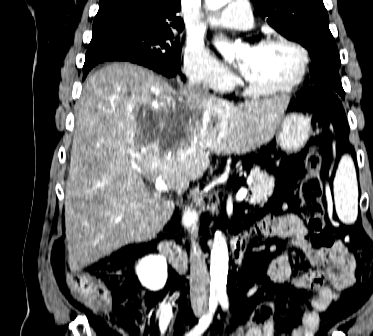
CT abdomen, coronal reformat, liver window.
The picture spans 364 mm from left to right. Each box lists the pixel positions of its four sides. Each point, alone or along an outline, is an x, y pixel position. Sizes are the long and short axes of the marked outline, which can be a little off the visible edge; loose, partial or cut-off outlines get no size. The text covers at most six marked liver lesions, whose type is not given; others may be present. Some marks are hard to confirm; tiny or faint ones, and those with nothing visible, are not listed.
This plane shows two marked areas that join into one lesion outside it. (1a) Large hypoattenuating part, in the liver, at (170, 121). (1b) Hyperattenuating part in the liver, at (208, 143). Part 1a's attenuation is about 55 HU; the adjacent liver is about 90 HU. It is heterogeneous, ranging from about 30 to 105 HU. It may consist of adjoining lesions.